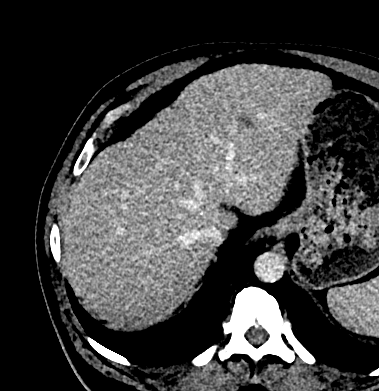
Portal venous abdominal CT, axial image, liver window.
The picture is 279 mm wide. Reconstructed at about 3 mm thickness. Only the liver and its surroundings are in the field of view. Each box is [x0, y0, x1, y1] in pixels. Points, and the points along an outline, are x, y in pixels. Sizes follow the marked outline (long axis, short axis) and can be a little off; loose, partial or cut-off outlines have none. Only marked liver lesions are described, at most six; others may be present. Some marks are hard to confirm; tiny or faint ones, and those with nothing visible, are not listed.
- Findings: This slice shows a rounded hypoattenuating, poorly enhancing lesion in the left liver lobe. This slice passes near its lower end.
- Appearance: It measures about 50 HU against about 90 HU in the liver around it.
- Position: It lies at (246, 121).
- Impression: Rounded hypoattenuating, poorly enhancing lesion in the left liver lobe on this slice.